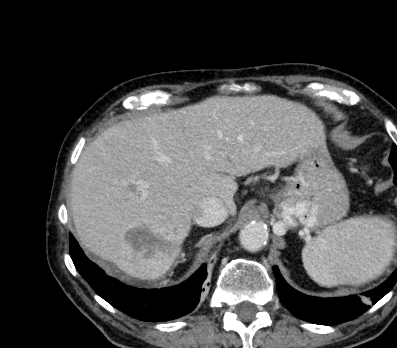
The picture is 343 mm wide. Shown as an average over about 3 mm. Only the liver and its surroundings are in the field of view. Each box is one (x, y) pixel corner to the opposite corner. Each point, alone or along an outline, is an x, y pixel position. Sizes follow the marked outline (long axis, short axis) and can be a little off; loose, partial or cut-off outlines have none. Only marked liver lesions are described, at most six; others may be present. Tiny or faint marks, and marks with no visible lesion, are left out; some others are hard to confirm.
CT of the upper abdomen with intravenous contrast, portal venous phase, transverse slice, soft-tissue window.
Description: Hypoattenuating mass in the right liver lobe, posteriorly. It is larger on the slices above. It is hypoattenuating to the liver parenchyma by about 50 HU (65 versus 115 HU). Position: (148, 245).
Conclusion: Hypoattenuating mass in the right liver lobe on this slice.